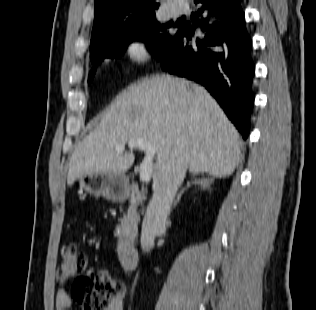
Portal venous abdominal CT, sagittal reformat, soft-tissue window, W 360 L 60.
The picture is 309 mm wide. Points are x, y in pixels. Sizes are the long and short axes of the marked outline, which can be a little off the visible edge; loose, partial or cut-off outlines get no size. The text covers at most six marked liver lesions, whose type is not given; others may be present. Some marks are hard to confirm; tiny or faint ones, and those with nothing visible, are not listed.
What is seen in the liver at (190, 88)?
Round hypoattenuating, poorly enhancing lesion in the right lobe, subcapsular, about 10 x 9 mm. It measures about 45 HU against about 80 HU in the liver around it.
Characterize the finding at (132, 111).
Lobulated hypoattenuating lesion in the liver. It is hypoattenuating to the liver parenchyma by about 20 HU (70 versus 90 HU). It could be a cluster of lesions or two adjacent lesions that have merged.